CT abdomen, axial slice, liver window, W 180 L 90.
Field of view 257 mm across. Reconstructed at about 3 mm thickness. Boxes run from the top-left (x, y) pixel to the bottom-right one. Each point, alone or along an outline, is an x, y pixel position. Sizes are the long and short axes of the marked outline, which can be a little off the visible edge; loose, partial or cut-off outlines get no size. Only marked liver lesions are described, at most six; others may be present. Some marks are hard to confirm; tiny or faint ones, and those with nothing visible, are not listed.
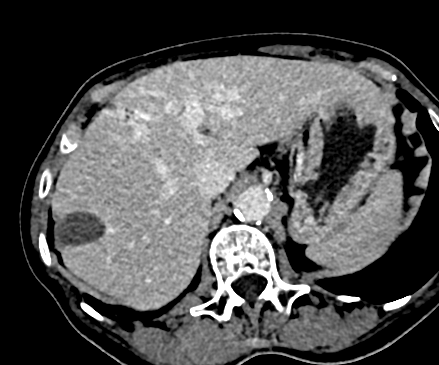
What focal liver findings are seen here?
Ovoid hypoattenuating focal lesion in the right liver lobe, about 28 x 19 mm.
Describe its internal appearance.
Its attenuation is about 55 HU; the adjacent liver is about 110 HU. Its margin is well defined.
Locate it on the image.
Outline: 79,212 96,217 102,224 103,231 96,239 89,242 77,245 63,244 57,236 59,223 67,215.